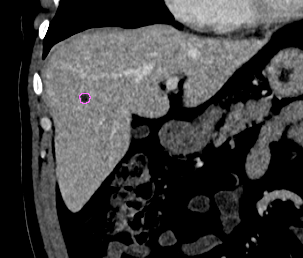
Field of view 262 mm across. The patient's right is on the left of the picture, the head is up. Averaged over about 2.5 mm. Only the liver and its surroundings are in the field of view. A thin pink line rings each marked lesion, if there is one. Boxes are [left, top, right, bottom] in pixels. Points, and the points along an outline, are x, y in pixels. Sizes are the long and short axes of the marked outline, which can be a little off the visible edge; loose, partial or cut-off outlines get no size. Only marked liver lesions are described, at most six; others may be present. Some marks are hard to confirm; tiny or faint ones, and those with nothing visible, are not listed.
Liver CT with intravenous contrast, portal venous phase, coronal reconstruction, narrow liver window (level 90, width 200 HU).
A hypoattenuating lesion is seen in the right hepatic lobe; it measures about 8 mm on this plane. It is too small to characterize.